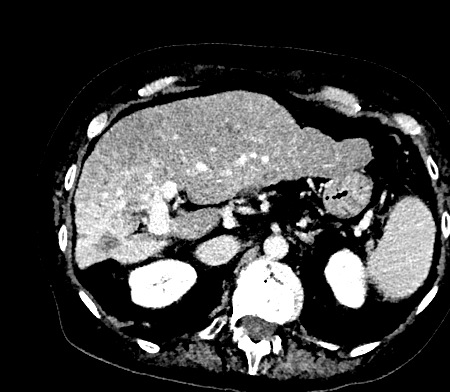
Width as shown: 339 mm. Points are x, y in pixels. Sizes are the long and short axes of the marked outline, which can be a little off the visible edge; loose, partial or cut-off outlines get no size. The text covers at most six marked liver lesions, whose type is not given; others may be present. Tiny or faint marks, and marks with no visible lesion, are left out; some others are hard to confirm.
CT of the upper abdomen, transverse slice, liver window.
Findings: There is a hypoattenuating focal lesion in the right liver lobe, measuring about 19 by 15 mm. It is hypoattenuating to the liver parenchyma by about 45 HU (60 versus 105 HU).
Conclusion: Hypoattenuating focal lesion in the right liver lobe, 1.9 cm on this slice.